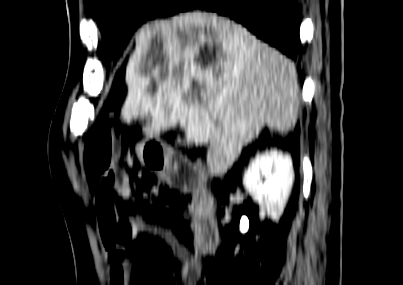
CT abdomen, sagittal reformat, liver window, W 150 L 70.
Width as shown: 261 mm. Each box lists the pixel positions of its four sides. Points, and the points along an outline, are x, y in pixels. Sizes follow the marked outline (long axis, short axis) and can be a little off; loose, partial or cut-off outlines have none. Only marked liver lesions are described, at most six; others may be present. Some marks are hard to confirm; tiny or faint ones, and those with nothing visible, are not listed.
Hypoattenuating mass mostly in the right hepatic lobe, about 6.5 x 5.9 cm. Its attenuation is about 75 HU; the adjacent liver is about 110 HU. It is heterogeneous, ranging from about 40 to 105 HU. Its edge follows (175, 19) (208, 23) (227, 54) (228, 68) (220, 92) (209, 99) (205, 107) (188, 107) (180, 99) (173, 99) (167, 88) (156, 95) (148, 95) (142, 77) (138, 76) (142, 31) (149, 23) (174, 23).